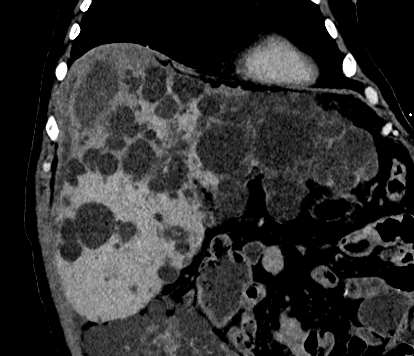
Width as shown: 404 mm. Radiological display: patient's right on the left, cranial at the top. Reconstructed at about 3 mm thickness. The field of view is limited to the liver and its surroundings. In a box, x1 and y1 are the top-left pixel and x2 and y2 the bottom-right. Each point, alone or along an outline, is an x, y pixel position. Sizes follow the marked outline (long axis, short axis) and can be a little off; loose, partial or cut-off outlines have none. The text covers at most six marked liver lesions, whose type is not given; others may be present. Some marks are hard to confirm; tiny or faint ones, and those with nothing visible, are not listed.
Portal venous CT of the liver, coronal reconstruction, liver window, W 180 L 70.
On this image: This plane shows at least 15 marked areas, which belong to at least two liver lesions. (1a) Large hypoattenuating part, in the left hepatic lobe, at (285, 147). (1b) Large hypoattenuating part in the liver, at (93, 108). (1c) Lobulated hypoattenuating part, 81 x 45 mm overall, mainly in the right lobe, outline 86,203 106,207 117,221 134,223 137,232 132,239 126,242 121,242 117,234 113,233 96,248 84,245 78,257 67,261 57,250 60,227 64,220 71,218. (1d) Hypoattenuating part mainly in the left lobe, 64 x 34 mm overall, outline 151,65 160,66 166,71 167,91 173,94 178,101 178,110 171,118 159,116 155,112 156,103 154,101 146,99 139,87 132,88 123,81 126,71 131,71 134,77 141,77 144,75 145,69. (1e) 33 x 25 mm hypoattenuating part in the left liver lobe, outline 175,76 189,77 198,80 203,85 203,93 196,97 193,97 188,101 183,101 175,92 175,85 174,84 174,77. (1f) Hypoattenuating part, in the liver, at (166, 271). Part 1a measures about 15 HU against about 80 HU in the liver around it. It could be a cluster of lesions or two adjacent lesions that have merged.
IMPRESSION: Multiple liver lesions in both lobes. All are hypoattenuating to the liver.